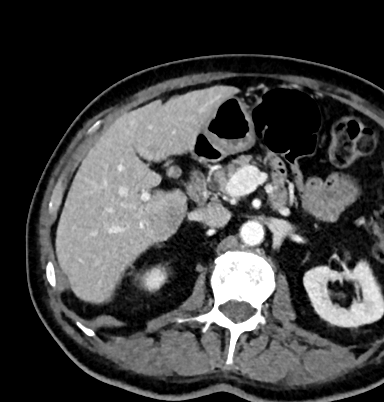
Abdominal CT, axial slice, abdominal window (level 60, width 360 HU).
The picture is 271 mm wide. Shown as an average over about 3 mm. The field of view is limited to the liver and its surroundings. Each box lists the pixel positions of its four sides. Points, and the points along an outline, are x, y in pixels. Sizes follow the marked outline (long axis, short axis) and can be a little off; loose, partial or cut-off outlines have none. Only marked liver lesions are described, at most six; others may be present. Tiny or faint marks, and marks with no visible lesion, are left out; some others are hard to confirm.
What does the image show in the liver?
There is a hypoattenuating lesion in the right hepatic lobe, abutting the liver capsule.
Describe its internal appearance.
It is hypoattenuating to the liver parenchyma by about 25 HU (95 versus 120 HU).
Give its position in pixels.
It lies at (166, 219).